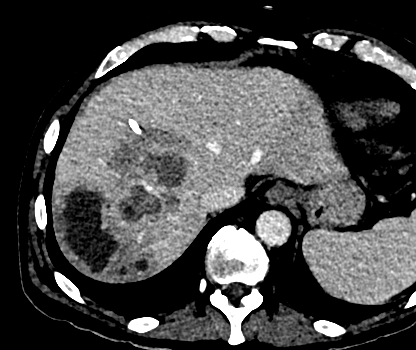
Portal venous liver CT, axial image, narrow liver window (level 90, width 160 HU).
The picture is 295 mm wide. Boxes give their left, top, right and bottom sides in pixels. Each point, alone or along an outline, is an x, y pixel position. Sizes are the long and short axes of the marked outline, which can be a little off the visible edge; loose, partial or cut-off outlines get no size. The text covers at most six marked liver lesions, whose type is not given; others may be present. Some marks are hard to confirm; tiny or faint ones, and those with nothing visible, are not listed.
On this image: This slice shows three marked areas that join into one lesion outside it. (1a) 80 by 45 mm hypoattenuating part in the right hepatic lobe, outline (79, 187) (100, 193) (106, 204) (103, 210) (104, 220) (121, 228) (135, 242) (135, 254) (148, 258) (152, 263) (148, 271) (134, 278) (110, 279) (102, 273) (92, 273) (66, 251) (57, 228) (56, 215) (64, 197). (1b) Hypoattenuating part mainly in the right lobe, 61 by 54 mm overall, outline (124, 144) (169, 151) (183, 158) (185, 175) (179, 184) (165, 187) (143, 181) (160, 197) (174, 195) (176, 205) (164, 207) (155, 217) (136, 222) (123, 219) (118, 204) (129, 182) (111, 162). (1c) Hypoattenuating part, in the liver, at (164, 138). Part 1a measures about 30 HU against about 100 HU in the liver around it. It is partially enhancing, ranging from about 15 to 85 HU.